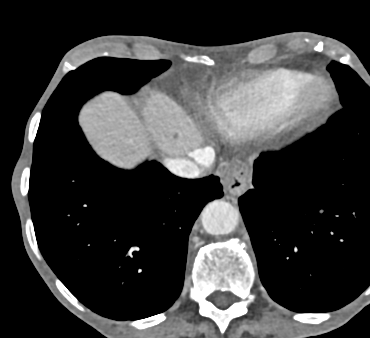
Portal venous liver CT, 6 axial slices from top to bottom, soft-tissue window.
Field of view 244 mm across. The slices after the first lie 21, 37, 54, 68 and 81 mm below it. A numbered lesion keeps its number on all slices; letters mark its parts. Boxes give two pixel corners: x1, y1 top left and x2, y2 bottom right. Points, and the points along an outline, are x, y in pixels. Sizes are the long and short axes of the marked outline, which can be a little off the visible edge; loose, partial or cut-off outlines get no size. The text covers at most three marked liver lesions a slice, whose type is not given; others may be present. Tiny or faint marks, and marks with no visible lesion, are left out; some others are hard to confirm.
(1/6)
(1) A hypoattenuating lesion is seen in the liver; it measures about 0.5 cm on this slice. At this size it is too small to characterize. Location on the image: x1=172 y1=133 x2=178 y2=139.
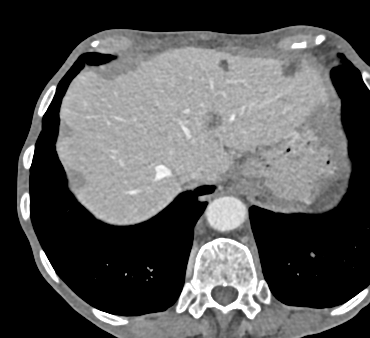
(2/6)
This slice shows at least three marked liver lesions. (2) Oval hypoattenuating focal lesion, 1.4 x 1.0 cm, in the left liver lobe, within x1=282 y1=59 x2=300 y2=76. (3) 1.1 x 1.0 cm rounded poorly enhancing, hypoattenuating lesion in the left liver lobe, within x1=206 y1=113 x2=220 y2=128. (4) 0.8 x 0.6 cm hypoattenuating focal lesion in the left liver lobe, within x1=219 y1=60 x2=227 y2=70. At this size, lesion 4 is too small to characterize. Lesion 2's attenuation is about 35 HU; the adjacent liver is about 120 HU.
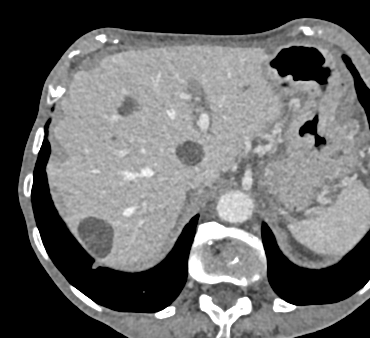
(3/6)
Five focal liver lesions are marked on this slice. (5) 2.8 x 2.0 cm hypoattenuating lesion in the right lobe, toward the back, subcapsular, within x1=78 y1=218 x2=112 y2=255. (6) 1.8 x 1.6 cm round hypoattenuating focal lesion in the liver, within x1=177 y1=141 x2=203 y2=165. (7) Hypoattenuating lesion, 1.3 x 1.1 cm, in the liver, within x1=118 y1=97 x2=137 y2=115. Lesion 5 is hypoattenuating to the liver parenchyma by about 95 HU (25 versus 120 HU). Its margin is well defined.
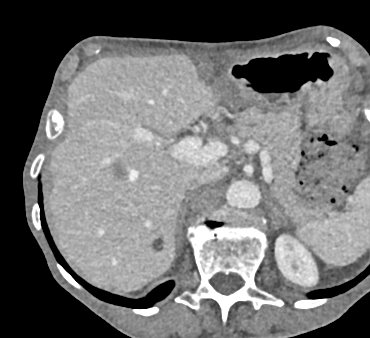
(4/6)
Two marked liver lesions are seen on this slice. (8) Hypoattenuating lesion, 0.9 x 0.7 cm, in the right hepatic lobe, posteriorly, within x1=152 y1=238 x2=162 y2=250. (9) Hypoattenuating lesion in the right lobe, at (119, 172). It is larger on the slices below. Lesion 8 is too small to characterize.
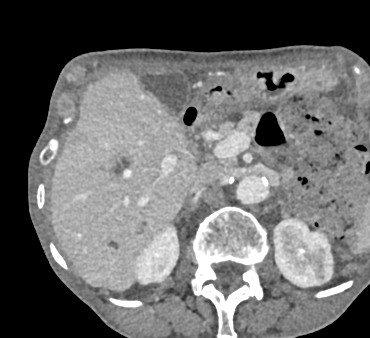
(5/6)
At least two marked liver lesions are seen on this slice. (9) Ovoid hypoattenuating, poorly enhancing lesion, 1.4 x 0.9 cm, in the right liver lobe, within x1=112 y1=157 x2=130 y2=175. (10) 0.6 x 0.4 cm hypoattenuating focal lesion in the right hepatic lobe, posteriorly, within x1=109 y1=241 x2=117 y2=248. Lesion 10 is too small to characterize. Lesion 9's attenuation is about 45 HU; the adjacent liver is about 125 HU. It is well defined.
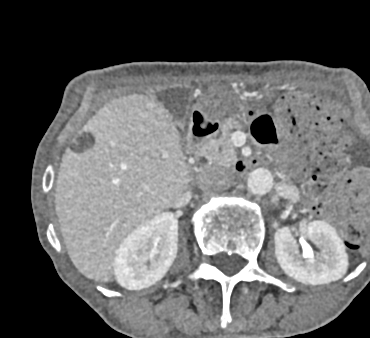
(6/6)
(11) This slice shows an ovoid hypoattenuating focal lesion in the right hepatic lobe, about 1.7 x 1.2 cm. Its attenuation is about 35 HU; the adjacent liver is about 125 HU. Its margin is well defined. Its bounding box is x1=70 y1=132 x2=94 y2=152.
IMPRESSION: The scan holds more than 15 marked liver lesions in both lobes. The largest is 2.4 x 2.6 x 2.0 cm in extent (transverse x anteroposterior x craniocaudal), about 5.6 mL.